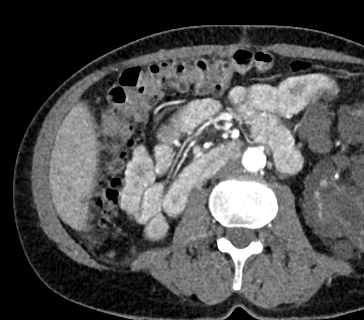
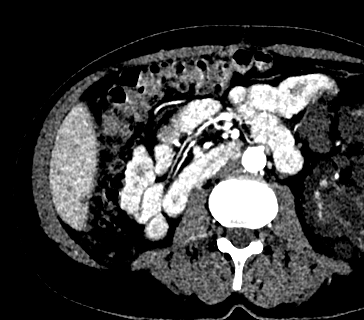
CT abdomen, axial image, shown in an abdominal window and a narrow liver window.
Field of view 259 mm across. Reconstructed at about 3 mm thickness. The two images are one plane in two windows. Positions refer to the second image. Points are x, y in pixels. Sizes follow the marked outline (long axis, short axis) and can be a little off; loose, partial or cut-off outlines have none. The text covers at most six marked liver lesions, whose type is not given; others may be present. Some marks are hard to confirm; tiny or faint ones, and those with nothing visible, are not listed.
Findings: Hypoattenuating lesion in the right lobe, about 0.6 cm. It is too small to characterize. Position: (84, 201).
Impression: Hypoattenuating lesion, 6 mm, in the right lobe.